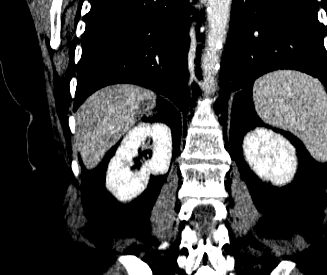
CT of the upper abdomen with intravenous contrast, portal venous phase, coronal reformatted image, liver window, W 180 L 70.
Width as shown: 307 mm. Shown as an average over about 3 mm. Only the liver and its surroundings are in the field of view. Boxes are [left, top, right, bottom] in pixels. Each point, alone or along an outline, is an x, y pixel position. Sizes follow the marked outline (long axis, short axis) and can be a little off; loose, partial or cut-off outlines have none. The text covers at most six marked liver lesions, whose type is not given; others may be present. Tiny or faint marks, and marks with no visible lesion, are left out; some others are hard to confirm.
A poorly enhancing, hypoattenuating lesion is seen in the right liver lobe; it measures about 15 x 12 mm on this plane. Its attenuation is about 40 HU; the adjacent liver is about 80 HU. Its bounding box is [138, 99, 151, 112].